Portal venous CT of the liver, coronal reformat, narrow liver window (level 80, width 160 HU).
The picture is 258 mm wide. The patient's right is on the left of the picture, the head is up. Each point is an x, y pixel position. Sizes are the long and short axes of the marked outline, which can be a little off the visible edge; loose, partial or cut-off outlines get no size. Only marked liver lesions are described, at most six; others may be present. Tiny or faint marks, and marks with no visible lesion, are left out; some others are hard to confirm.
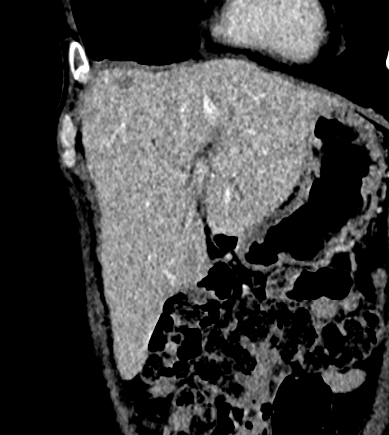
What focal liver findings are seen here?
A round hypoattenuating lesion is seen in the liver; it measures about 11 by 9 mm on this plane.
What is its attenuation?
It measures about 70 HU against about 95 HU in the liver around it.
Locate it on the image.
Position: (124, 82).